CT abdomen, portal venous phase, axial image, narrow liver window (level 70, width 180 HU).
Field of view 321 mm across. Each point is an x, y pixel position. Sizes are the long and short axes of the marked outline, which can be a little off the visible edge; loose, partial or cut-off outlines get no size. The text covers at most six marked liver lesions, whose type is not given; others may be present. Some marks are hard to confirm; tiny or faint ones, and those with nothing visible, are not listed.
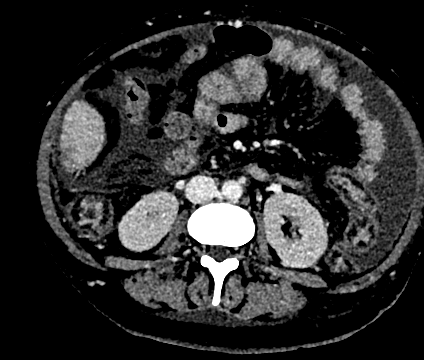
A hypoattenuating focal lesion is seen in the right lobe. Its attenuation is about 65 HU; the adjacent liver is about 90 HU. Position: (69, 152).